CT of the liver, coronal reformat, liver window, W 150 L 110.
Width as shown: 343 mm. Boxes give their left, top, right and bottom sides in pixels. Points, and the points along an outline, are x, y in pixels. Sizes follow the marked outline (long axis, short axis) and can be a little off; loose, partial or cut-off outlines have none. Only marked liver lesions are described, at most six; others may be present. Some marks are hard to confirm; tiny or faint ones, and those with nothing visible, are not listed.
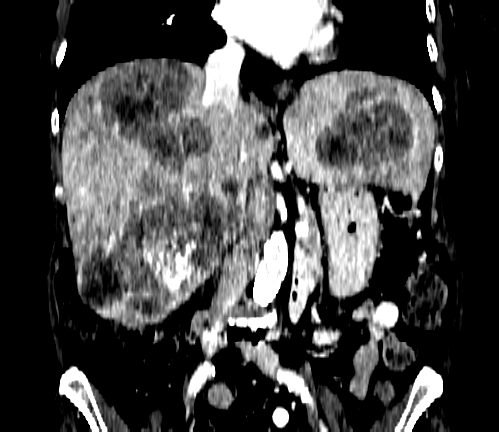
Description: This plane shows five marked areas, which belong to two liver lesions. (1a) Large lobulated heterogeneous part mainly in the right lobe, at (168, 248). (1b) Lobulated hypoattenuating part, 92 x 69 mm overall, in the liver, abutting the liver capsule, outline (151, 57) (172, 57) (191, 70) (196, 91) (185, 112) (197, 113) (210, 131) (208, 152) (187, 156) (181, 169) (155, 165) (137, 139) (121, 139) (113, 126) (105, 126) (95, 99) (94, 104) (86, 104) (85, 96) (95, 95) (105, 70) (129, 61) (150, 61). (1c) Large hypoattenuating part in the left hepatic lobe, at (370, 132). (1d) Ovoid hypoattenuating part, 10 x 8 mm, in the liver, outline (260, 127) (266, 127) (266, 130) (268, 131) (268, 139) (259, 139) (258, 131) (260, 130). (2) Hypoattenuating lesion, in the right liver lobe, at (84, 132). This plane passes near its edge. Part 1a is heterogeneous, ranging from about 45 to 170 HU. Its outline is notched, as when neighboring lesions touch.
IMPRESSION: Multiple liver lesions in both lobes.